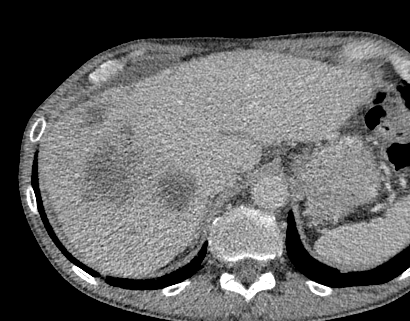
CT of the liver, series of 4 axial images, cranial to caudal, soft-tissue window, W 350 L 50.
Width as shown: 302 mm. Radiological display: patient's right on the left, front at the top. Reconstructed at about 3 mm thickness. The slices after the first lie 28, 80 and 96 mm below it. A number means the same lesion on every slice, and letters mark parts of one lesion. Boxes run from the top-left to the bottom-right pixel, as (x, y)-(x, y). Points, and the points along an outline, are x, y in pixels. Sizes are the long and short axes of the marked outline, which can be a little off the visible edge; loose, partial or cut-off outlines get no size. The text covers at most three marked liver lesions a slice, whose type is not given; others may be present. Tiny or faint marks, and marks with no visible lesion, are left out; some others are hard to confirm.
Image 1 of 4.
One marked liver lesion appears as at least three separate parts on this slice. (1a) 53 x 45 mm hypoattenuating part in the right lobe, within (83, 139)-(149, 204). (1b) 32 x 31 mm hypoattenuating part mainly in the right lobe, within (154, 171)-(196, 211). (1c) 24 x 18 mm hypoattenuating part in the right lobe, within (83, 99)-(109, 127). Part 1a measures about 45 HU against about 80 HU in the liver around it.
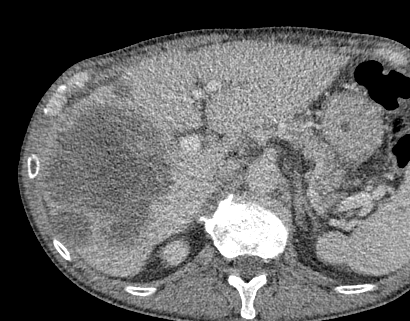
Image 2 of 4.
There are three marked areas on this slice; they are parts of two liver lesions. (1a) Hypoattenuating part, 108 x 95 mm, in the right hepatic lobe, within (39, 103)-(171, 246). (1b) Hypoattenuating part, 34 x 26 mm, in the right liver lobe, toward the back, within (50, 208)-(92, 246). (2) Hypoattenuating lesion, 15 x 13 mm, in the right liver lobe, toward the front, within (113, 80)-(130, 98). Part 1a is hypoattenuating to the liver parenchyma by about 50 HU (35 versus 85 HU).
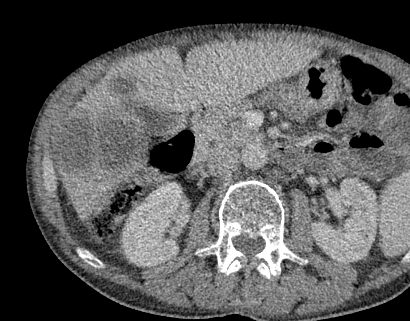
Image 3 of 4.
Two focal liver lesions are marked on this slice. (1) Large hypoattenuating mass in the right lobe, at (119, 141). (3) Hypoattenuating lesion, 21 x 18 mm, in the right liver lobe, toward the front, within (109, 74)-(136, 98). Lesion 1 measures about 30 HU against about 75 HU in the liver around it.
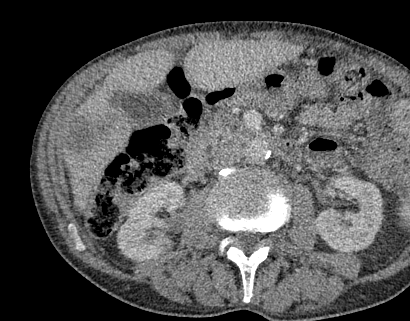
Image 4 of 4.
(1) Hypoattenuating mass in the right lobe. This slice passes near its lower end. It measures about 45 HU against about 75 HU in the liver around it. Position: (79, 135).
Summary: Three liver lesions are marked in the scan in the right lobe.